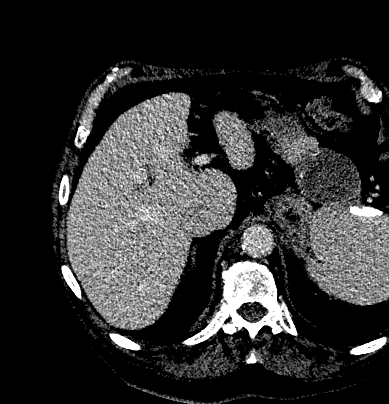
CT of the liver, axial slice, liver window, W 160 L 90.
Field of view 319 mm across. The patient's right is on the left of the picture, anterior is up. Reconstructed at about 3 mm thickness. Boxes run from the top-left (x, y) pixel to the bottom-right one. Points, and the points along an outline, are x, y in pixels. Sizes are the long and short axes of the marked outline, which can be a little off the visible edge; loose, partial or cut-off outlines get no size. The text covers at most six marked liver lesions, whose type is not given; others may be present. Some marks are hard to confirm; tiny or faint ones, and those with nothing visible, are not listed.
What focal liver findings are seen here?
There is a rounded hypoattenuating mass lesion in the left lobe, measuring about 5.6 x 4.8 cm.
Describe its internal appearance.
It measures about 45 HU against about 85 HU in the liver around it.
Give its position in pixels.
Outline: 319,149 331,149 343,157 347,158 356,166 359,177 359,191 353,198 345,199 335,204 315,205 309,200 304,198 299,193 295,181 295,167 305,155 314,150.